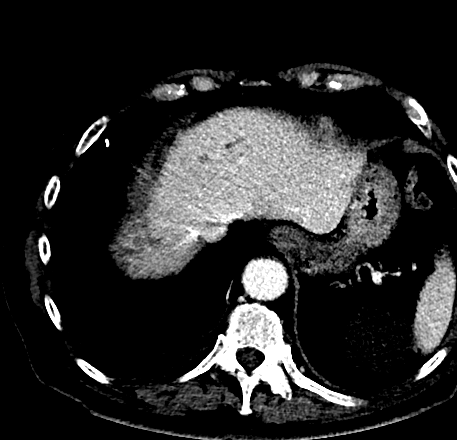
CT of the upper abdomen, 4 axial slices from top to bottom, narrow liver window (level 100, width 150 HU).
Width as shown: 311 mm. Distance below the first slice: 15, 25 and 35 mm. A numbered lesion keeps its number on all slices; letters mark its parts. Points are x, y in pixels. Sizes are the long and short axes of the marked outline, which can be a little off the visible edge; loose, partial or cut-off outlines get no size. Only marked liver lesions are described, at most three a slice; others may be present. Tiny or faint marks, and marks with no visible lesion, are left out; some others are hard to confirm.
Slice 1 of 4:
(1) A hypoattenuating mass is seen in the right hepatic lobe. It measures about 85 HU against about 110 HU in the liver around it. Position: (137, 242).
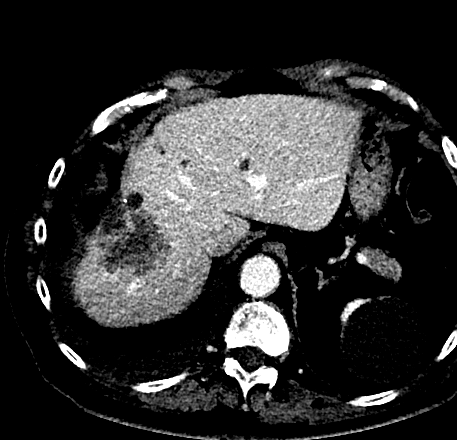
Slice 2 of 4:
This slice shows three marked liver lesions. (1) Hypoattenuating lesion, mainly in the right lobe, at (132, 245). (2) Hypoattenuating focal lesion, 8 x 6 mm, in the left liver lobe, at (244, 165). (3) Hypoattenuating lesion, in the liver, at (184, 162). It is larger on the slices above. At this size, lesion 2 is too small to characterize. Lesion 1's attenuation is about 70 HU; the adjacent liver is about 120 HU. It is heterogeneous, ranging from about 35 to 105 HU.
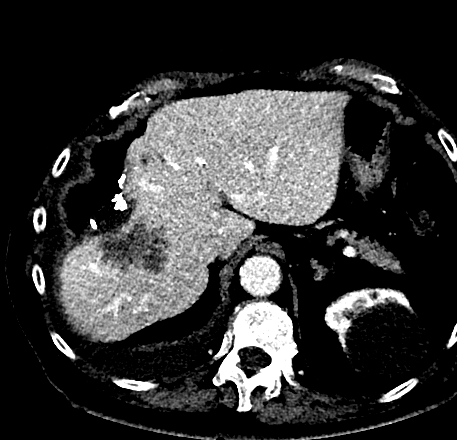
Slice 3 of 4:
Two marked liver lesions are seen on this slice. (1) Hypoattenuating mass, in the right lobe, at (124, 246). (4) Hypoattenuating lesion, 5 mm, in the liver, at (144, 159). At this size, lesion 4 is too small to characterize. Lesion 1 measures about 70 HU against about 125 HU in the liver around it. It is heterogeneous, ranging from about 40 to 105 HU.
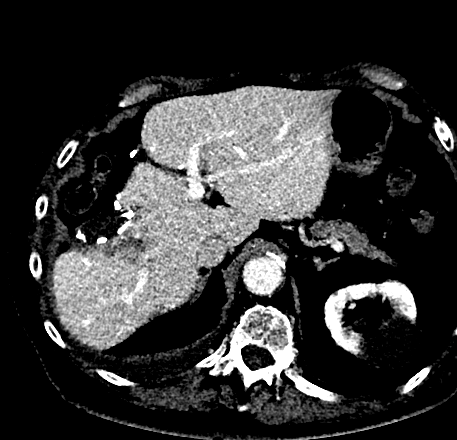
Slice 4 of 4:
(1) There is a lobulated hypoattenuating lesion in the right lobe. It is larger on the slices above. It is hypoattenuating to the liver parenchyma by about 30 HU (95 versus 125 HU). Its attenuation is heterogeneous, from about 60 to 120 HU. It lies at (133, 247).
Summary: Four marked liver lesions are seen on these slices in both lobes.